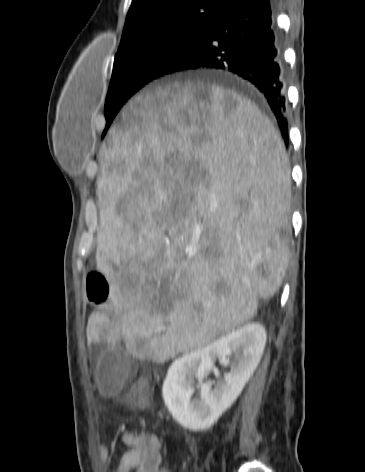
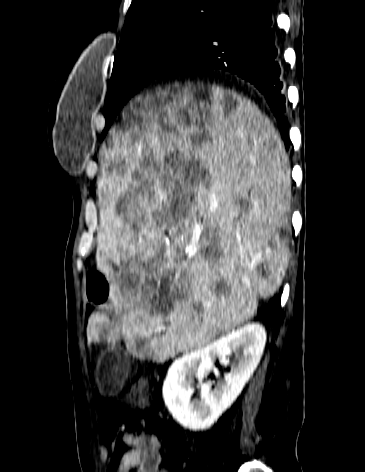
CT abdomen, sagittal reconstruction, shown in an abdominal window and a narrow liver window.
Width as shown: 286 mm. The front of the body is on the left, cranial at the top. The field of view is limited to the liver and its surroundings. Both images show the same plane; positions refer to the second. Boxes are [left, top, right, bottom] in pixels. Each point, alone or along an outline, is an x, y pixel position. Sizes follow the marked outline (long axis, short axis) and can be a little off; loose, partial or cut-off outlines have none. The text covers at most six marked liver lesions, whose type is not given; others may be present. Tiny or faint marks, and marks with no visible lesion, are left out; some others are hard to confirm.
- Findings: This plane shows nine marked areas, which belong to three liver lesions. (1a) Large hypoattenuating part, mostly in the right hepatic lobe, at (160, 193). (1b) Large hypoattenuating part, in the right lobe, at (198, 113). (1c) Ovoid hypoattenuating part, 30 x 17 mm, in the right lobe, within [200, 225, 221, 262]. (2) Hypoattenuating focal lesion, in the right lobe, toward the back, at (281, 236). (1d) 18 x 13 mm hypoattenuating part in the right hepatic lobe, within [133, 335, 150, 357]. (1e) Hypoattenuating part in the right liver lobe, toward the back, at (241, 206).
- Appearance: Part 1a's attenuation is about 80 HU; the adjacent liver is about 105 HU. Its attenuation is heterogeneous, from about 50 to 105 HU. Its outline is notched, as when neighboring lesions touch.
- Impression: Multiple liver lesions in the right lobe. All are hypoattenuating to the liver.